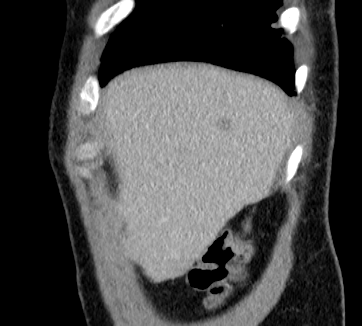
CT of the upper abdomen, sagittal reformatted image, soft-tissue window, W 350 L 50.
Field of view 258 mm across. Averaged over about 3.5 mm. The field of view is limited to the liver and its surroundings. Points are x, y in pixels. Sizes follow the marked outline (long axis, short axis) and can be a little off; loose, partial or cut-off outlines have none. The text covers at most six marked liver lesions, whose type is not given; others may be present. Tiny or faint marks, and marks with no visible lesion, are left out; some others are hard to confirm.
On this image: There is a hypoattenuating focal lesion in the right hepatic lobe, measuring about 11 by 10 mm. Its attenuation is about 70 HU; the adjacent liver is about 105 HU. Location on the image: (224, 124).
Impression: Hypoattenuating focal lesion in the right hepatic lobe, up to 1.1 cm here.